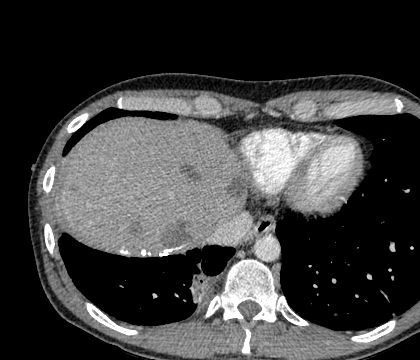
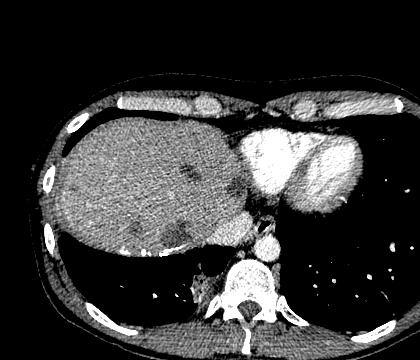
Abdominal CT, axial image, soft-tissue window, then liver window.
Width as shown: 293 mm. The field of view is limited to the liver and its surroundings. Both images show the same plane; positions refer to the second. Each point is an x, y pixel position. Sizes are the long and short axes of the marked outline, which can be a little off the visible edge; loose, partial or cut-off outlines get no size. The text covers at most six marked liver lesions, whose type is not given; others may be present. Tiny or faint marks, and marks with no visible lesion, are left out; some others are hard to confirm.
This slice shows five marked liver lesions. (1) Ovoid hypoattenuating lesion, 25 by 18 mm, in the right lobe, posteriorly, at (178, 234). (2) 17 by 10 mm ovoid hypoattenuating lesion in the liver, at (189, 170). (3) Round hypoattenuating lesion, 13 by 12 mm, in the liver, at (236, 188). (4) Rounded hypoattenuating focal lesion in the right liver lobe, toward the back, at (135, 228). It is larger on the slices below. (5) Hypoattenuating focal lesion, 5 mm, in the right hepatic lobe, at (73, 188). At this size, lesion 5 is too small to characterize. Lesion 1 is hypoattenuating to the liver parenchyma by about 40 HU (40 versus 80 HU).